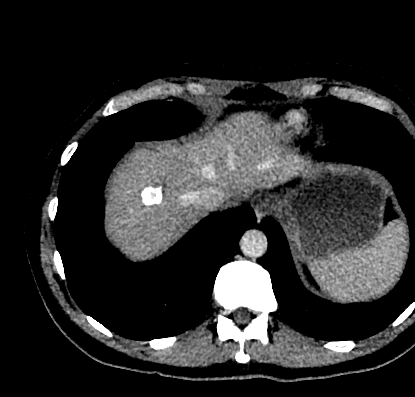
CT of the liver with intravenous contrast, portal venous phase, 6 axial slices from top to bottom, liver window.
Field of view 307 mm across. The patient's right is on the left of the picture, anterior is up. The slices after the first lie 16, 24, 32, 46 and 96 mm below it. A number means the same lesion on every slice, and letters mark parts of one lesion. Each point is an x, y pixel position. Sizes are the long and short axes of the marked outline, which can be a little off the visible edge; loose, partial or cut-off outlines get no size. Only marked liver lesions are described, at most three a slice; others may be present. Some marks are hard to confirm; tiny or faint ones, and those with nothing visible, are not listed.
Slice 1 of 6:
(1) A markedly hyperattenuating lesion is seen in the right hepatic lobe; it measures about 15 by 14 mm on this slice. It contains markedly hyperattenuating material (over 500 HU).
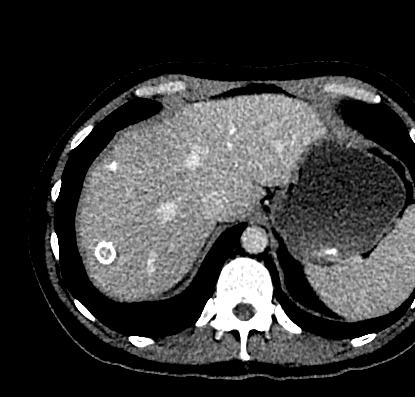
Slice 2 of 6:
Two focal liver lesions are marked on this slice. (2) Round hyperattenuating focal lesion, 15 by 15 mm, in the right lobe, toward the back, at (104, 254). (3) Hyperattenuating focal lesion in the right lobe, at (112, 167). This slice passes near its upper end. Lesion 2 is hyperattenuating to the liver parenchyma by about 45 HU (140 versus 95 HU).
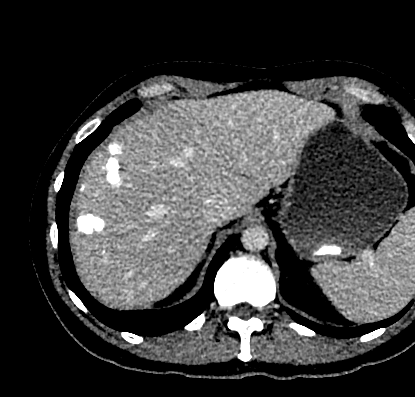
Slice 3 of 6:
Three focal liver lesions are marked on this slice. (4) 21 by 15 mm ovoid markedly hyperattenuating lesion in the right liver lobe, at (87, 223). (3) Markedly hyperattenuating lesion, 18 by 10 mm, in the right hepatic lobe, at (112, 168). (5) Hyperattenuating lesion in the right hepatic lobe, anteriorly, at (113, 148). Lesion 4 contains markedly hyperattenuating material (over 300 HU).
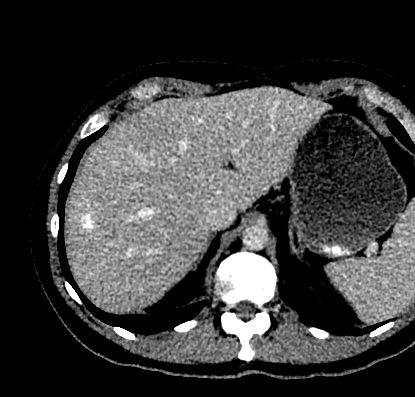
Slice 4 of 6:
(4) A hyperattenuating lesion is seen in the right liver lobe. It is larger on the slices above. It lies at (86, 223).
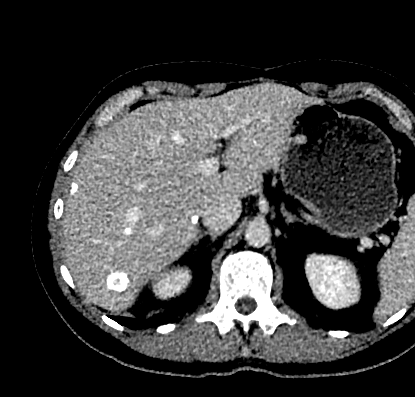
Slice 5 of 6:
(6) This slice shows a round markedly hyperattenuating lesion in the right liver lobe, toward the back, about 15 by 14 mm. A markedly hyperattenuating focus of over 300 HU lies within it.
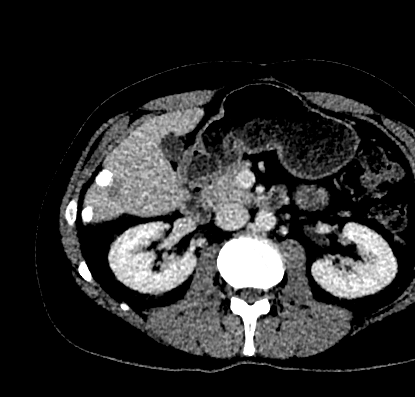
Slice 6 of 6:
Two marked liver lesions are seen on this slice. (7) Hypoattenuating focal lesion in the right liver lobe, at (113, 189). (8) 7 mm markedly hyperattenuating focal lesion in the right lobe, subcapsular, at (88, 214). At this size, lesion 8 is too small to characterize. Lesion 7's attenuation is about 75 HU; the adjacent liver is about 105 HU. A markedly hyperattenuating focus of over 300 HU lies within it.
Conclusion: These slices show eight marked liver lesions in the right lobe.